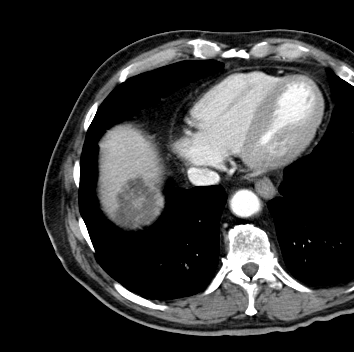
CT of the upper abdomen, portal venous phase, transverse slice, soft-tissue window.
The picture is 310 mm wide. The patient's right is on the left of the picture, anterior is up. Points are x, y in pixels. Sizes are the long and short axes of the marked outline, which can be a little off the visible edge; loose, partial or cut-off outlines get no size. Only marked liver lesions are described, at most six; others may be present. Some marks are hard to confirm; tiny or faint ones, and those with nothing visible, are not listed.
{"findings": "This slice shows a hypoattenuating mass in the right hepatic lobe, abutting the liver capsule, about 44 by 38 mm.", "appearance": "Its attenuation is about 30 HU; the adjacent liver is about 100 HU.", "impression": "Hypoattenuating mass, 4.4 cm, in the right hepatic lobe."}